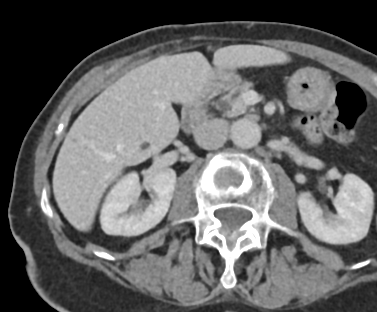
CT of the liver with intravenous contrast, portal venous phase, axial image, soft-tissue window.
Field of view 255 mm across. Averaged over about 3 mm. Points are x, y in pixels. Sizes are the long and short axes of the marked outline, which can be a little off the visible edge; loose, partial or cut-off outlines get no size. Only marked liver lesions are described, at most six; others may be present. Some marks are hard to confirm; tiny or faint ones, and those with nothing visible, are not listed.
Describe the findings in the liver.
This slice shows a hypoattenuating lesion in the right liver lobe, about 0.7 cm. At this size it is too small to characterize.
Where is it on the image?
It lies at (144, 146).